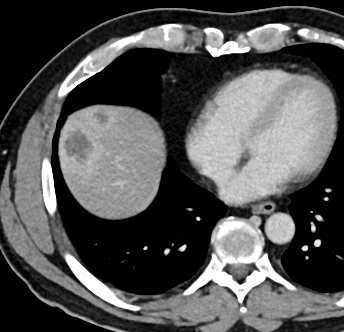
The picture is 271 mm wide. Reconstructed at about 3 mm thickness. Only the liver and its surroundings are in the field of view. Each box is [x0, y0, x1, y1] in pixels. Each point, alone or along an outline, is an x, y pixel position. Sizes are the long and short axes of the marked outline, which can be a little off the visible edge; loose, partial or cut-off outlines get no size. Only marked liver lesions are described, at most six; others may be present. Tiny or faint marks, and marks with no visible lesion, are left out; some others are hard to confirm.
Liver CT with intravenous contrast, portal venous phase, transverse slice, abdominal window (level 50, width 350 HU).
{"findings": "This slice shows two marked liver lesions. (1) 2.5 x 2.1 cm poorly enhancing, hypoattenuating lesion in the right liver lobe, within [64, 131, 91, 161]. (2) 1.2 x 1.0 cm poorly enhancing, hypoattenuating lesion in the right liver lobe, within [95, 110, 107, 123].", "appearance": "Lesion 1's attenuation is about 45 HU; the adjacent liver is about 110 HU.", "impression": "Two liver lesions in the right lobe, the largest 2.5 cm on this slice."}